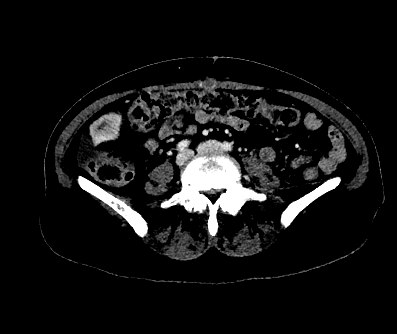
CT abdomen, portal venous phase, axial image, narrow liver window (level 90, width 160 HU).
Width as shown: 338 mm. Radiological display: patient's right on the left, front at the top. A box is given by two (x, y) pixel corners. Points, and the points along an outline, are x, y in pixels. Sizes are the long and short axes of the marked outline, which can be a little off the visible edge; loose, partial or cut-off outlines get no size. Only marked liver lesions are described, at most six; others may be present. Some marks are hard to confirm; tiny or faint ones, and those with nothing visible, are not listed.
On this image: This slice shows a lesion in the right lobe, toward the front, subcapsular. It shows heterogeneous contrast enhancement, from about 50 to 115 HU. Position: (104, 128).
Summary: Lesion in the right lobe.